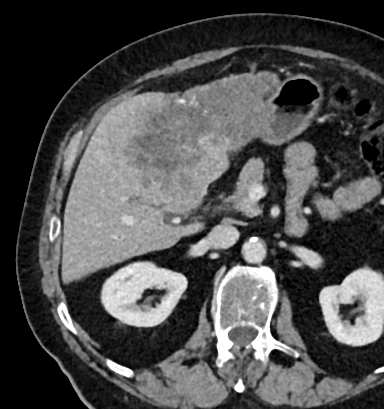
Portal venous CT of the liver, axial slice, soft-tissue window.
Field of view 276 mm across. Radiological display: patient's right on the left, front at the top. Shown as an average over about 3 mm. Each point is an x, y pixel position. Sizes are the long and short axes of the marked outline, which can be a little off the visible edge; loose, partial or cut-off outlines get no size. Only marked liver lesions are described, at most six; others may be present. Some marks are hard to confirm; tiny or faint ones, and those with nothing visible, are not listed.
On this image: A large lobulated hypoattenuating lesion is seen in the liver. It measures about 55 HU against about 95 HU in the liver around it. It is partially enhancing, ranging from about 30 to 90 HU. Its outline is notched, as when neighboring lesions touch. Position: (166, 148).
Conclusion: Large lobulated hypoattenuating lesion in the liver.